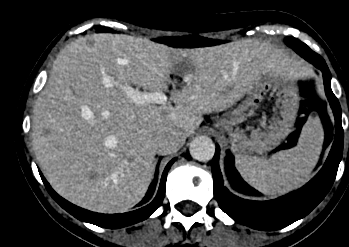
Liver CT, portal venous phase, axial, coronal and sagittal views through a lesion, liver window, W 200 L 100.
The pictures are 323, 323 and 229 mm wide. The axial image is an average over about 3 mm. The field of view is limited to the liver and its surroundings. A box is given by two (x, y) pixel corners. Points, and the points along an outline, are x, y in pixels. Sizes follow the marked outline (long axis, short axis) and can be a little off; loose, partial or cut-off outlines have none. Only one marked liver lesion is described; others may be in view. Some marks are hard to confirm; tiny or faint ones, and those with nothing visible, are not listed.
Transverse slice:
There is a round hypoattenuating lesion in the left liver lobe, measuring about 23 x 19 mm. It is hypoattenuating to the liver parenchyma by about 30 HU (75 versus 105 HU). Its edge follows (184, 57) (189, 58) (192, 61) (195, 67) (195, 70) (193, 73) (184, 76) (175, 75) (172, 72) (172, 63) (175, 59).
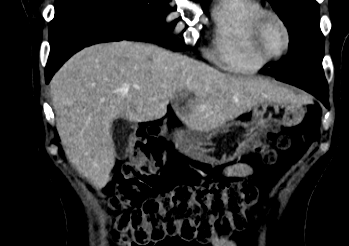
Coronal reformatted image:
28 x 23 mm. Its edge follows (181, 87) (193, 92) (195, 95) (192, 111) (188, 115) (185, 116) (180, 115) (171, 103) (171, 99) (174, 92) (177, 89) (180, 89).
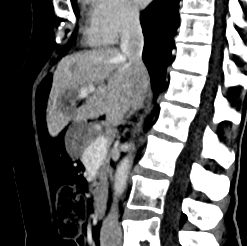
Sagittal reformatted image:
28 x 18 mm. Its edge follows (68, 87) (71, 87) (72, 89) (74, 89) (77, 92) (77, 96) (74, 103) (75, 110) (73, 115) (71, 116) (66, 115) (65, 113) (60, 111) (57, 107) (57, 99) (60, 93) (64, 89) (67, 89).
IMPRESSION: The lesion has a longest axial diameter of 23 mm over all slices, spans 27 mm from top to bottom and holds about 5.9 mL.